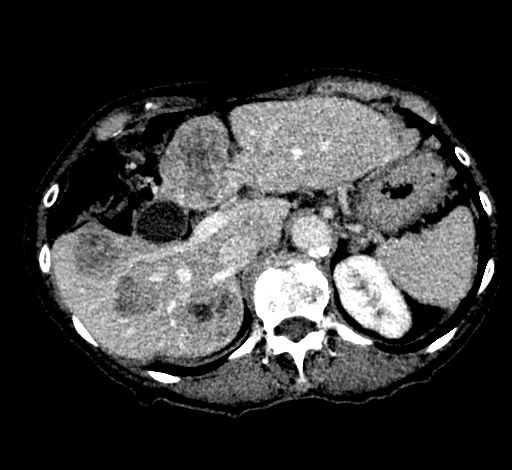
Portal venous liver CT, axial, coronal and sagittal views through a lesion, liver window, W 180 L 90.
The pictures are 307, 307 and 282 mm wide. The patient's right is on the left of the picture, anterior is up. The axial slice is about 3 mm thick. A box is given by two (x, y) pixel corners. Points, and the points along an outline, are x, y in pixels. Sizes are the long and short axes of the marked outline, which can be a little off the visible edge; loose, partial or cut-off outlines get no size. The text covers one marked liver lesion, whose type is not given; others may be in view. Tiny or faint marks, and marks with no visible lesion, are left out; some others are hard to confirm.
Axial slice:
This slice shows a hypoattenuating lesion mostly in the right hepatic lobe. It measures about 85 HU against about 110 HU in the liver around it. It enhances only in part, measuring from about 30 to 115 HU. It lies at (217, 311).
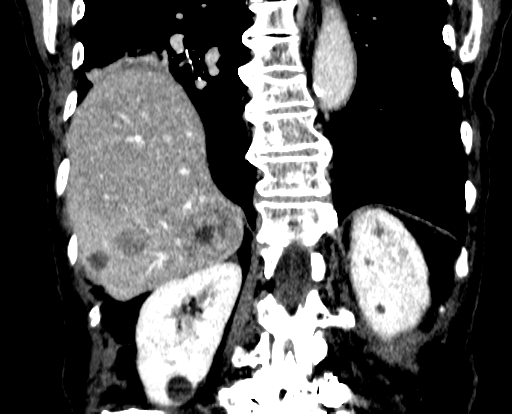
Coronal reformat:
4.1 x 3.1 cm. Outline: (213, 203) (226, 205) (234, 210) (238, 225) (238, 239) (230, 251) (218, 258) (209, 259) (208, 261) (193, 261) (192, 259) (186, 258) (182, 252) (184, 242) (182, 231) (183, 225) (188, 218) (196, 215).
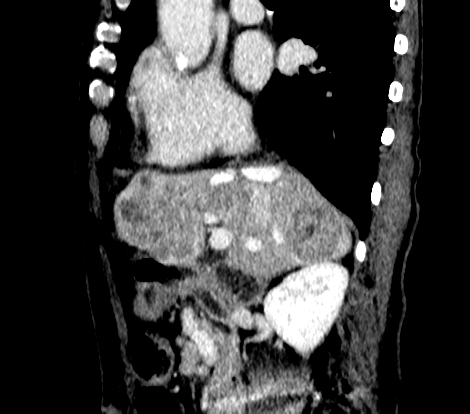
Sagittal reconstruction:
3.4 x 3.1 cm. Outline: (311, 203) (318, 203) (319, 205) (325, 205) (329, 208) (339, 230) (334, 251) (324, 258) (307, 258) (306, 256) (301, 256) (293, 249) (287, 237) (287, 232) (294, 219) (294, 213) (299, 208) (310, 205).
Impression: Hypoattenuating lesion mostly in the right hepatic lobe.